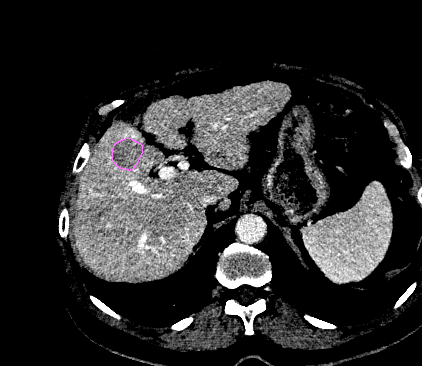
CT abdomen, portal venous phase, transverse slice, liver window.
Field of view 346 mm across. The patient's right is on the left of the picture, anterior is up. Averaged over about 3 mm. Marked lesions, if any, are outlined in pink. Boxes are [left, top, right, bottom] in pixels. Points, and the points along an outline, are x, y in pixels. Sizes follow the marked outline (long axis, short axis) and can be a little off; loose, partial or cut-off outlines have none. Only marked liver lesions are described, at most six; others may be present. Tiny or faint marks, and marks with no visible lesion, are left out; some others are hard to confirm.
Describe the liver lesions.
There is a round hypoattenuating lesion in the liver, measuring about 26 by 24 mm.
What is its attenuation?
It is hypoattenuating to the liver parenchyma by about 20 HU (95 versus 115 HU).